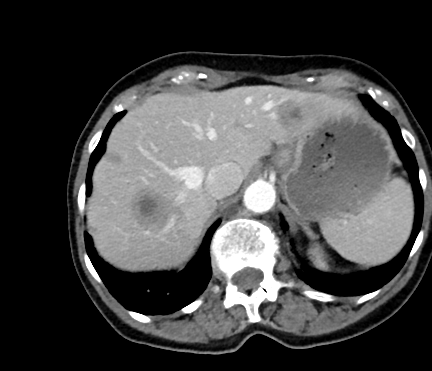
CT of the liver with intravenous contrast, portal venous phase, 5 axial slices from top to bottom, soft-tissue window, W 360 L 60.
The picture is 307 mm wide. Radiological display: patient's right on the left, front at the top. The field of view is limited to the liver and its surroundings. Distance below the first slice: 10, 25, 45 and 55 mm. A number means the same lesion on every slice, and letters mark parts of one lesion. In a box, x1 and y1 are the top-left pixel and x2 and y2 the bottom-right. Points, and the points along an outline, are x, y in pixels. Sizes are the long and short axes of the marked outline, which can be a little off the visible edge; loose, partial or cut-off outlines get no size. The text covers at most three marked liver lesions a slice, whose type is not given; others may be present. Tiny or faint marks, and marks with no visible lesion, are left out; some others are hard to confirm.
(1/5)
This slice shows two marked liver lesions. (1) 3.5 x 2.8 cm hypoattenuating lesion in the right lobe, within x1=132 y1=189 x2=180 y2=228. (2) 2.2 x 2.0 cm rounded hypoattenuating focal lesion mostly in the left hepatic lobe, within x1=277 y1=100 x2=305 y2=129. Lesion 1's attenuation is about 75 HU; the adjacent liver is about 115 HU. It enhances only in part, measuring from about 30 to 100 HU.
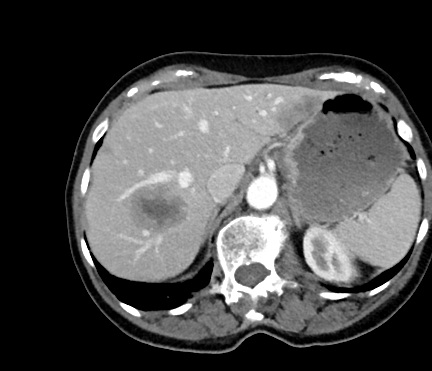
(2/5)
Two focal liver lesions are marked on this slice. (1) 4.2 x 3.5 cm hypoattenuating mass lesion in the right lobe, within x1=129 y1=184 x2=185 y2=231. (2) Hypoattenuating lesion, in the left lobe, at (290, 118). Lesion 1 measures about 70 HU against about 115 HU in the liver around it. It enhances only in part, measuring from about 25 to 95 HU.
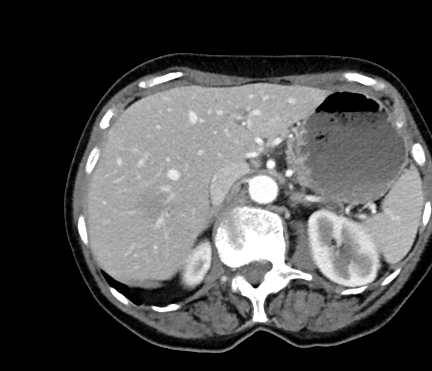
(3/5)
(1) There is a hypoattenuating focal lesion in the right lobe. This slice passes near its lower end. Its attenuation is about 90 HU; the adjacent liver is about 115 HU. It lies at (155, 205).
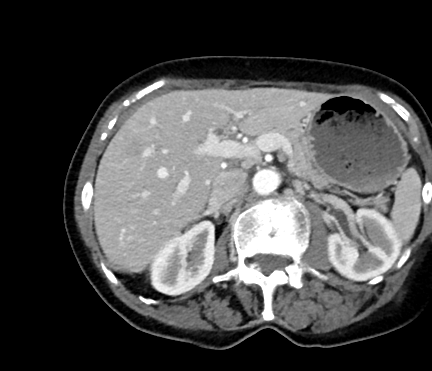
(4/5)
(3) There is a hypoattenuating lesion in the right liver lobe. This slice passes near its upper end. It measures about 105 HU against about 125 HU in the liver around it. Location on the image: (135, 147).
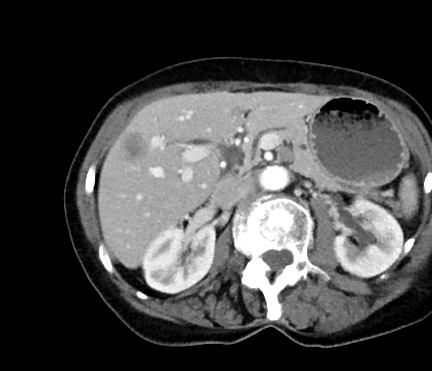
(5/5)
(3) This slice shows a round hypoattenuating lesion in the right hepatic lobe, about 2.1 x 2.0 cm. It is hypoattenuating to the liver parenchyma by about 45 HU (80 versus 125 HU). Position: x1=121 y1=133 x2=147 y2=160.
Summary: The scan holds three marked liver lesions in both lobes.